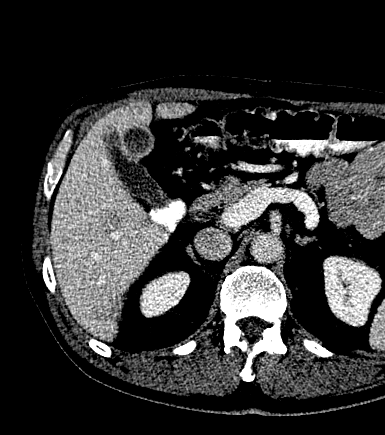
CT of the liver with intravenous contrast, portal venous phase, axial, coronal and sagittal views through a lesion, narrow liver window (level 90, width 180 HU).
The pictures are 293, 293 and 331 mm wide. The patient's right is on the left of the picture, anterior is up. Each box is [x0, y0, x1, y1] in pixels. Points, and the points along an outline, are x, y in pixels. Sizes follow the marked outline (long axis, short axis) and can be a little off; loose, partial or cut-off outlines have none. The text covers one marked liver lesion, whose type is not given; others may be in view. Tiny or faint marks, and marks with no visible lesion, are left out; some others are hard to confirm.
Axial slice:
Poorly enhancing, hypoattenuating focal lesion mostly in the right hepatic lobe, about 2.2 x 2.1 cm. Its attenuation is about 35 HU; the adjacent liver is about 110 HU. Its edge follows 132,128 142,129 149,136 150,146 142,153 132,154 127,151 124,145 124,134 126,131.
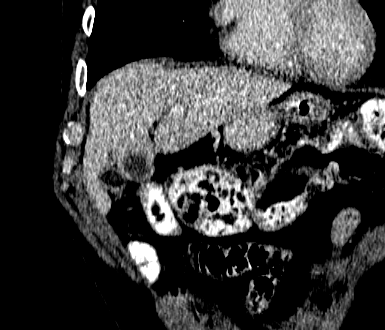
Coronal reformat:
2.2 x 1.9 cm. Its edge follows 129,152 139,153 140,155 144,156 150,167 150,170 145,176 131,177 126,173 123,168 123,161 127,153.
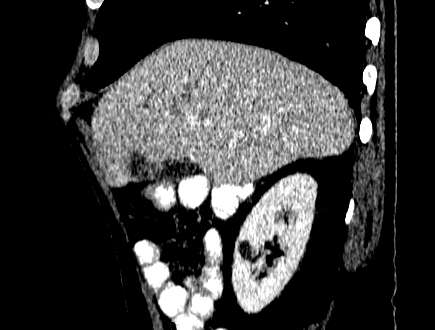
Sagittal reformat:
2.3 x 1.9 cm. Its outline runs through 134,152 144,153 150,160 153,161 154,170 150,176 132,176 128,168 128,160 131,153.
IMPRESSION: The lesion spans 21 mm transverse, 21 mm anteroposterior and 20 mm craniocaudal, volume about 4.7 mL.